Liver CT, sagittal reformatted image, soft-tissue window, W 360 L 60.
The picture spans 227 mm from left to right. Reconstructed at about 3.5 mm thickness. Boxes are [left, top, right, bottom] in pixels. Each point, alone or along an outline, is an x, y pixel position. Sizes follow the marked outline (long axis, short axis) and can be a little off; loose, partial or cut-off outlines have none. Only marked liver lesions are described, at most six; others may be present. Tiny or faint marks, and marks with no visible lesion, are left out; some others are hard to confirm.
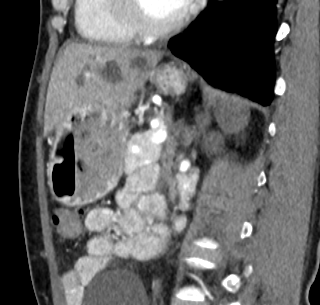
FINDINGS: Four marked liver lesions are seen on this plane. (1) Hypoattenuating lesion, in the left hepatic lobe, at (110, 72). (2) Hypoattenuating lesion in the left hepatic lobe, at (138, 64). (3) 8 by 6 mm hypoattenuating lesion in the left liver lobe, outline 80,75 84,77 82,85 78,85 76,82 77,77. (4) Hypoattenuating lesion in the left liver lobe, at (86, 67). At this size, lesion 3 is too small to characterize. Lesion 1 is hypoattenuating to the liver parenchyma by about 70 HU (20 versus 90 HU).
Impression: Multiple liver lesions in the left lobe. All are hypoattenuating to the liver.